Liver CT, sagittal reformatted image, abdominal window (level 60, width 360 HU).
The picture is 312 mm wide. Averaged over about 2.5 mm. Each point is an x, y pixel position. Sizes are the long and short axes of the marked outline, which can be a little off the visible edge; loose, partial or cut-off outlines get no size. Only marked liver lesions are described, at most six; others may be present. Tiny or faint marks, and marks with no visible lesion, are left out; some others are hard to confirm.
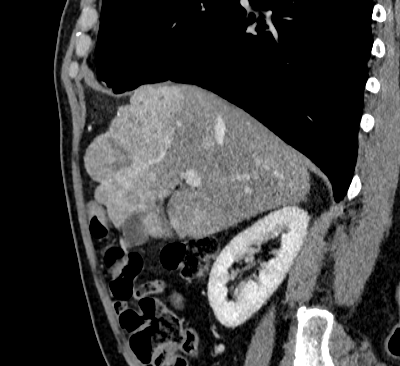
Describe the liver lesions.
There are four marked areas on this plane; they are parts of two liver lesions. (1a) Large part, in the liver, at (132, 134). (2a) Hyperattenuating part, in the liver, at (151, 219). (1b) Part, in the liver, subcapsular, at (100, 193). (2b) Hyperattenuating part, in the liver, at (157, 234).
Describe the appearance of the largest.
Part 1a is heterogeneous, ranging from about 55 to 120 HU. Its outline is notched, as when neighboring lesions touch.